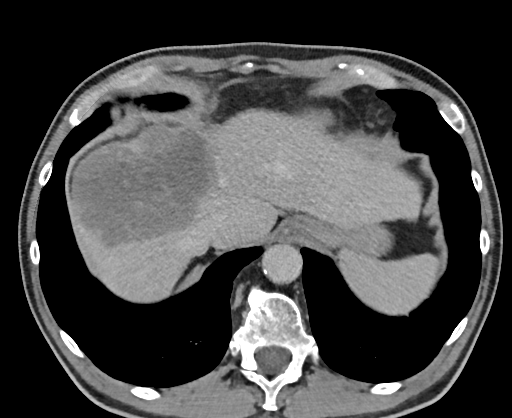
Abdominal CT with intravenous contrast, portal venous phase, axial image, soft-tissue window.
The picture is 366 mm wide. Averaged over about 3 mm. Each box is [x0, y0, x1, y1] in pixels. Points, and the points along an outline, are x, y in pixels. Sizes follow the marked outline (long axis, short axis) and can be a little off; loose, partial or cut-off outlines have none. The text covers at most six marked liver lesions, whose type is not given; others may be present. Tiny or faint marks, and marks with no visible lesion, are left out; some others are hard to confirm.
Oval poorly enhancing, hypoattenuating mass mostly in the right hepatic lobe, about 108 x 77 mm. Its attenuation is about 45 HU; the adjacent liver is about 95 HU. Location on the image: [71, 128, 214, 246].